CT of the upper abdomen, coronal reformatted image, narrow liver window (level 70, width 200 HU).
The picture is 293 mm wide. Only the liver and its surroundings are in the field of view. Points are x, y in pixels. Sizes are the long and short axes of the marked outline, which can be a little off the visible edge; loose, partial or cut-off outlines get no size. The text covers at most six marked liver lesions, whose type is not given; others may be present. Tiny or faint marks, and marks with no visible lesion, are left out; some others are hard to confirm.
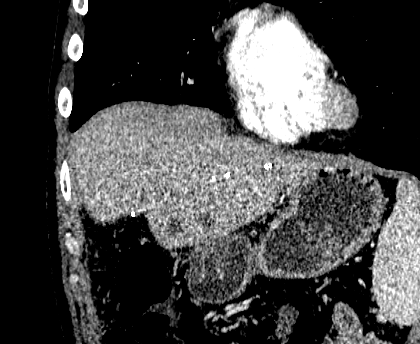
This plane shows two marked liver lesions. (1) 12 x 11 mm hypoattenuating focal lesion in the liver, at (207, 220). (2) Hypoattenuating lesion, 12 x 11 mm, in the liver, at (174, 227). Lesion 1 measures about 40 HU against about 85 HU in the liver around it.